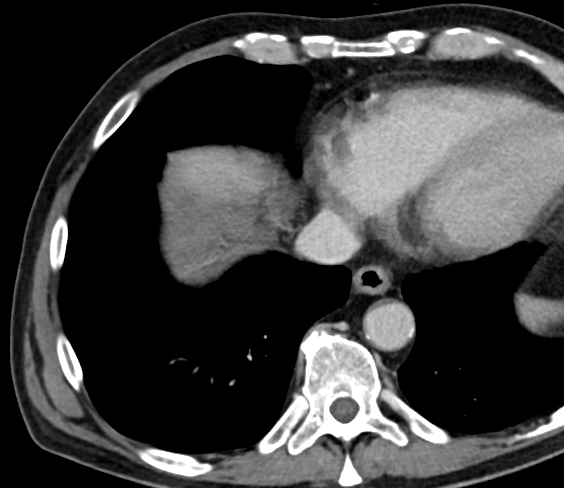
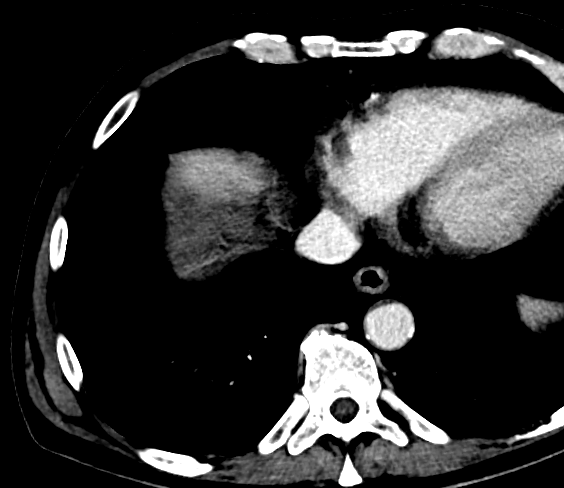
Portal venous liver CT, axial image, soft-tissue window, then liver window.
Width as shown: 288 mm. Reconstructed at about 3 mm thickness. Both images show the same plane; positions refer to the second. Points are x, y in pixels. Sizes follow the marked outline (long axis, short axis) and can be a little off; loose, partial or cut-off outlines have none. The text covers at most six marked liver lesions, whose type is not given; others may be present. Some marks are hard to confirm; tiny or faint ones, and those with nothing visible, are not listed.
{"findings": "Lesion mostly in the right hepatic lobe.", "position": "(209, 238).", "impression": "Lesion mostly in the right hepatic lobe."}